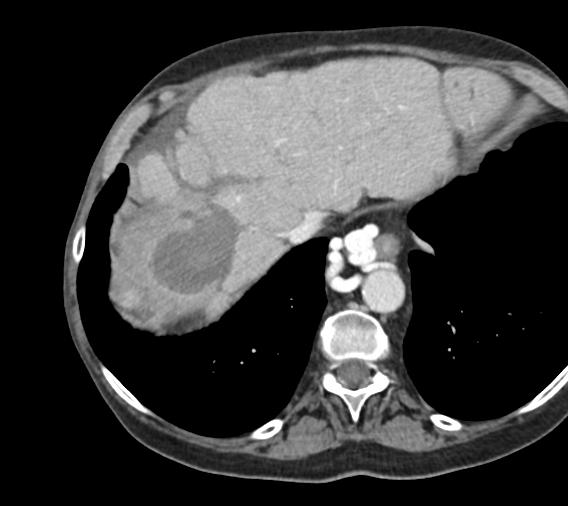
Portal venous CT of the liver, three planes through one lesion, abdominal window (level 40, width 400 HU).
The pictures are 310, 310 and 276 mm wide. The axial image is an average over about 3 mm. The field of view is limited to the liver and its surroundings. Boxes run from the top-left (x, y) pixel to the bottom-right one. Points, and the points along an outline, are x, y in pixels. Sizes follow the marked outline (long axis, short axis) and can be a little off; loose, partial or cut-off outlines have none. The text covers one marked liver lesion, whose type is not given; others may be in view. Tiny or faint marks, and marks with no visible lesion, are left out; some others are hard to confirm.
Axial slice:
Ovoid poorly enhancing, hypoattenuating mass lesion in the right lobe, about 5.4 x 3.7 cm. It is hypoattenuating to the liver parenchyma by about 60 HU (45 versus 105 HU). It is well defined. It lies within (150, 208) to (238, 293).
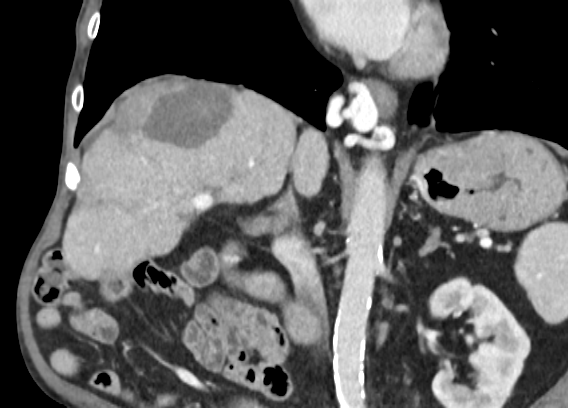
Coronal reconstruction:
5.1 x 3.5 cm. Its bounding box is (144, 81) to (233, 147).
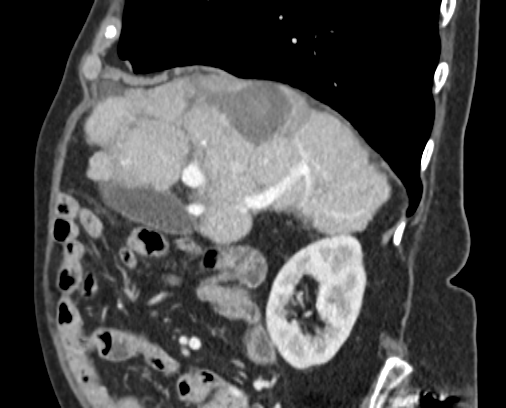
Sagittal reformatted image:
4.4 x 3.6 cm. Position: (211, 81) to (291, 145).
Conclusion: The lesion spans 52 mm transverse, 48 mm anteroposterior and 37 mm craniocaudal, volume about 36 mL.